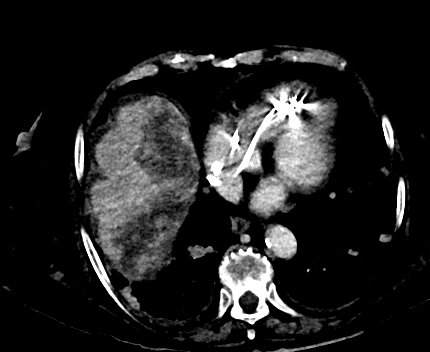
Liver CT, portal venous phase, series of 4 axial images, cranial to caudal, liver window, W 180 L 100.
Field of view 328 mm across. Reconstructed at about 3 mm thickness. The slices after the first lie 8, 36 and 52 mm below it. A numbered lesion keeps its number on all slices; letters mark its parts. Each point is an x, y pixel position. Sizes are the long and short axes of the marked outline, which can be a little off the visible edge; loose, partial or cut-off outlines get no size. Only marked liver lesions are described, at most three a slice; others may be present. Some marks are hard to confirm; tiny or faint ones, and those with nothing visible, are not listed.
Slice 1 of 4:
(1) A large hypoattenuating lesion is seen mainly in the right lobe, subcapsular. It is larger on the slices below. Its attenuation is about 55 HU; the adjacent liver is about 105 HU. It enhances only in part, measuring from about 30 to 90 HU. Position: (164, 153).
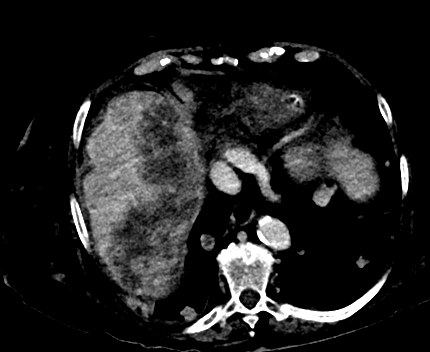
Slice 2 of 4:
(1) This slice shows a large lobulated hypoattenuating lesion mostly in the right hepatic lobe. It measures about 60 HU against about 105 HU in the liver around it. It is partially enhancing, ranging from about 30 to 90 HU. It lies at (151, 234).
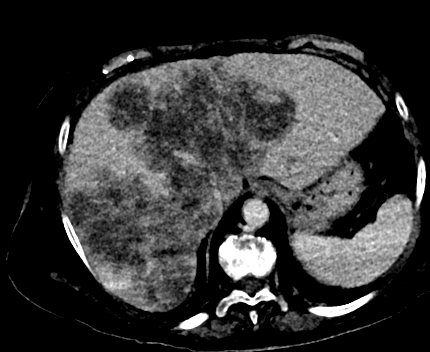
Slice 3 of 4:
(1) A hypoattenuating lesion is seen in the liver; it measures about 194 x 139 mm overall on this slice. Its attenuation is about 60 HU; the adjacent liver is about 110 HU. It is partially enhancing, ranging from about 35 to 95 HU.
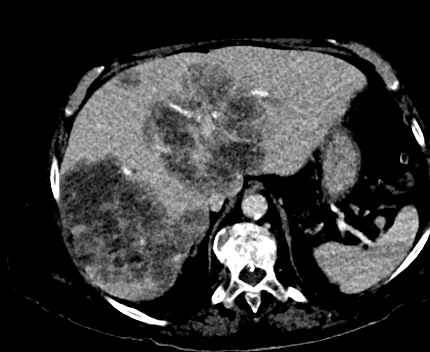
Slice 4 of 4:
There are three marked areas on this slice; they are parts of two liver lesions. (1a) Lobulated hypoattenuating part, 118 x 96 mm overall, in the right hepatic lobe, at (122, 233). (1b) Lobulated hypoattenuating part in the liver, 100 x 92 mm overall, at (236, 148). (2) 16 x 13 mm hypoattenuating focal lesion in the right hepatic lobe, anteriorly, at (129, 78). Part 1a is hypoattenuating to the liver parenchyma by about 55 HU (60 versus 115 HU). It is partially enhancing, ranging from about 35 to 90 HU.
Summary: Marked liver lesions in both lobes, with areas that join one another between slices.